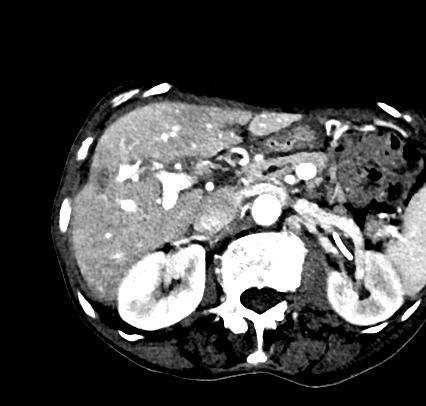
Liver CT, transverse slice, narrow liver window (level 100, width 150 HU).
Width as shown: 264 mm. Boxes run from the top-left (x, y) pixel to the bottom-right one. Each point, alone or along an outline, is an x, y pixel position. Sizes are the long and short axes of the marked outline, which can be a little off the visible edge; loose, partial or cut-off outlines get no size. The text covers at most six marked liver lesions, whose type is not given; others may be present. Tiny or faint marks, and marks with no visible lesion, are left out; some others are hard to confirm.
On this image: A hypoattenuating lesion is seen in the liver; it measures about 14 by 12 mm on this slice. It measures about 90 HU against about 120 HU in the liver around it. Location on the image: (93, 168) to (111, 190).
Conclusion: Hypoattenuating lesion in the liver, 1.4 cm on this slice.